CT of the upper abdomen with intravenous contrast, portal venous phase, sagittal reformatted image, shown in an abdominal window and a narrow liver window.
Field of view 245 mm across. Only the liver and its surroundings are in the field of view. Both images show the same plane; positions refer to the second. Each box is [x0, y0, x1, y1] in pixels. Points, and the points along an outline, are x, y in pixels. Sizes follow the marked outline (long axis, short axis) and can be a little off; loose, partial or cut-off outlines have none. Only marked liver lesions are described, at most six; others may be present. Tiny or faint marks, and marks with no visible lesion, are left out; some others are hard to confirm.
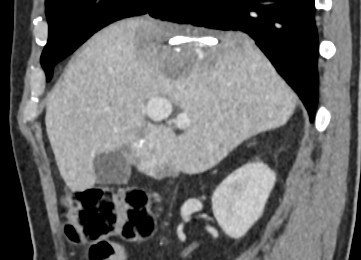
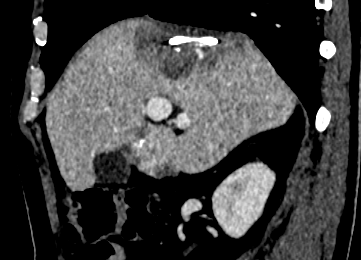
Description: This plane shows four marked areas, which belong to two liver lesions. (1) Lobulated heterogeneous lesion, 7.6 x 3.9 cm overall, in the liver, subcapsular, outline 153,22 189,25 213,32 201,41 208,46 221,46 224,43 224,35 232,32 241,34 244,42 242,48 226,53 214,70 195,68 188,76 173,80 165,76 154,62 143,61 137,56 134,45 135,32 141,26. (2a) Slightly hypoattenuating part in the right lobe, at (138, 138). Only its margin lies in this plane. (2b) Oval hypoattenuating, poorly enhancing part, in the right liver lobe, at (166, 170). Only its margin lies in this plane. (2c) Hypoattenuating part in the right liver lobe, at (137, 157). Only its margin lies in this plane. Lesion 1's attenuation is heterogeneous, from about 35 to 215 HU. It may consist of adjoining lesions. It contains markedly hyperattenuating material (over 1000 HU) at (176, 40).
Summary: Multiple liver lesions, up to 7.6 cm here.